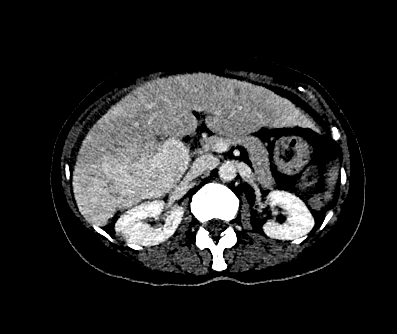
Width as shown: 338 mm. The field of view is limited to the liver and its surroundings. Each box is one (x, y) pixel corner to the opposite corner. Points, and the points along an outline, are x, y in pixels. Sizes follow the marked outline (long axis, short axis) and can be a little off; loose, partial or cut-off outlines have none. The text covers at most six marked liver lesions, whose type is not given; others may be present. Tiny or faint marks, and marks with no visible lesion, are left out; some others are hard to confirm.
Liver CT, portal venous phase, transverse slice, liver window, W 160 L 90.
- Findings: There is a hypoattenuating lesion in the left hepatic lobe, measuring about 4 mm. It is too small to characterize.
- Position: It lies within (235, 89) to (238, 92).
- Impression: Hypoattenuating lesion, 4 mm, in the left hepatic lobe.